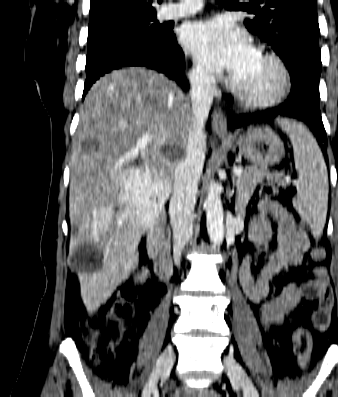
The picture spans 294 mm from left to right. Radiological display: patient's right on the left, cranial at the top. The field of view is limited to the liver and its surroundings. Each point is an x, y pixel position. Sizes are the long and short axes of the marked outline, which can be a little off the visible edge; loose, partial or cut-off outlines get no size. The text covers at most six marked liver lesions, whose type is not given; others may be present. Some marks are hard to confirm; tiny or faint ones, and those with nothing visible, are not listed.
CT of the upper abdomen with intravenous contrast, portal venous phase, coronal reformat, liver window, W 200 L 80.
- Findings: This plane shows at least six marked areas, which belong to at least four liver lesions. (1a) Hyperattenuating part mainly in the right lobe, at (147, 196). (2) 3.1 x 3.0 cm round poorly enhancing, hypoattenuating lesion in the right hepatic lobe, at (86, 258). (1b) Hypoattenuating, poorly enhancing part, 2.3 x 2.1 cm, in the liver, at (174, 152). (3) Hypoattenuating lesion in the right hepatic lobe, at (88, 146). This plane passes near its edge. (1c) Hypoattenuating, poorly enhancing part in the right hepatic lobe, at (137, 162). (4) Hyperattenuating lesion in the right lobe, at (104, 212). Only its margin lies in this plane.
- Appearance: Part 1a measures about 140 HU against about 100 HU in the liver around it.
- Impression: Multiple liver lesions.